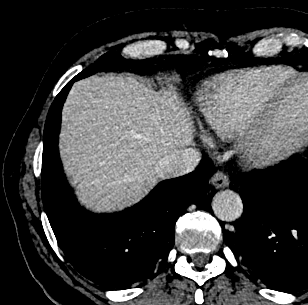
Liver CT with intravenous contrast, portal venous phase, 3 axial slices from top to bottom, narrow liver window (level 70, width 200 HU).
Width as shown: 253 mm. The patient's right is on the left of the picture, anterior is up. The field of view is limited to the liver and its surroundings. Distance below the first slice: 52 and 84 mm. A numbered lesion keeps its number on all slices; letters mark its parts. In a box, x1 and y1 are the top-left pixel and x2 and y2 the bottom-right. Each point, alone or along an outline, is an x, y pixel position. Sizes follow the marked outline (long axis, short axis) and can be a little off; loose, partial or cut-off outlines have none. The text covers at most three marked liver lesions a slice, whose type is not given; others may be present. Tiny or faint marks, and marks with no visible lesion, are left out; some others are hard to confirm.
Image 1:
No marked lesion here.
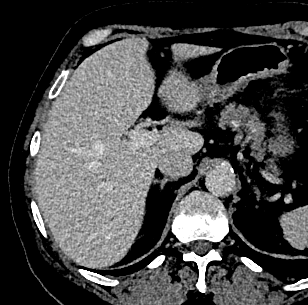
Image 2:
No liver lesion is outlined on this slice.
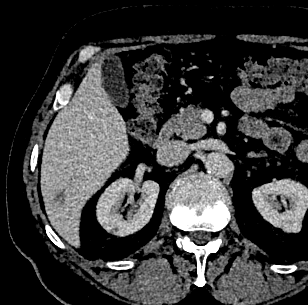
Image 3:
(1) There is a poorly enhancing, hypoattenuating focal lesion in the right hepatic lobe. Its attenuation is about 55 HU; the adjacent liver is about 90 HU. Position: (59, 199).
IMPRESSION: One marked liver lesion is seen on these slices in the right lobe.